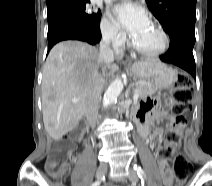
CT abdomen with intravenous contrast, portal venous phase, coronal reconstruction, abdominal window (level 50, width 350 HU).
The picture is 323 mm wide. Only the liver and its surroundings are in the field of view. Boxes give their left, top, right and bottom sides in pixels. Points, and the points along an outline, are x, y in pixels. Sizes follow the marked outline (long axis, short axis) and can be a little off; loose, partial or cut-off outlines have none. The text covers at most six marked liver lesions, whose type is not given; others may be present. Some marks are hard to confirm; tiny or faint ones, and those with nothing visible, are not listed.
- Findings: This plane shows at least four marked areas, which belong to at least three liver lesions. (1a) 64 x 52 mm hypoattenuating part in the liver, within left=63, top=51, right=98, bottom=88. (2) 24 x 16 mm hypoattenuating lesion in the right lobe, within left=47, top=85, right=56, bottom=100. (3) Hypoattenuating focal lesion, 12 x 8 mm, in the right lobe, within left=47, top=122, right=54, bottom=126. (1b) 6 mm hypoattenuating part in the right lobe, within left=55, top=62, right=57, bottom=65.
- Appearance: Part 1a's attenuation is about 85 HU; the adjacent liver is about 105 HU.
- Impression: Multiple liver lesions, up to 6.4 cm here. All are hypoattenuating to the liver.